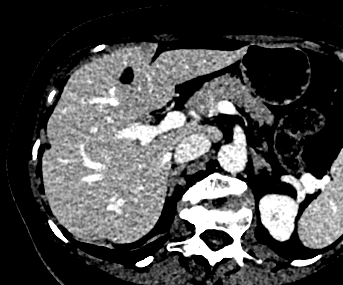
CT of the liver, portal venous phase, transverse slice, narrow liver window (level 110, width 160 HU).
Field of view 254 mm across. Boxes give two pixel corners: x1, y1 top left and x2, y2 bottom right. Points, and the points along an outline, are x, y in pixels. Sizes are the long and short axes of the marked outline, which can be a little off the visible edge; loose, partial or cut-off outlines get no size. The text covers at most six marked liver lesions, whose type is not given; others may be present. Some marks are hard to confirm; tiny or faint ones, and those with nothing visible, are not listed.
{"findings": "An oval hypoattenuating focal lesion is seen in the liver; it measures about 13 by 10 mm on this slice.", "appearance": "It is well defined.", "position": "It lies within x1=120 y1=67 x2=133 y2=83.", "impression": "Oval hypoattenuating focal lesion, 1.3 cm, in the liver."}